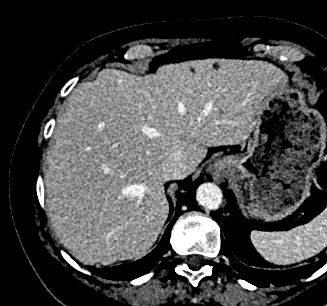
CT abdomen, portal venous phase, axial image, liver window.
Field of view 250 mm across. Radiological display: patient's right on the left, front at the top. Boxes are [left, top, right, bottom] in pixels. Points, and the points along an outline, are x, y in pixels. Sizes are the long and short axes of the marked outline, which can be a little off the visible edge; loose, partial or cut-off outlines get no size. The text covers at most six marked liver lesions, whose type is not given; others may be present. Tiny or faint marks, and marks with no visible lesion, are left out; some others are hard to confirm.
Two marked liver lesions are seen on this slice. (1) 6 mm hypoattenuating lesion in the left hepatic lobe, outline 215,62 219,65 217,69 213,68 213,64. (2) 5 mm hypoattenuating lesion in the left lobe, within [190, 67, 194, 72]. At this size, lesion 2 is too small to characterize.